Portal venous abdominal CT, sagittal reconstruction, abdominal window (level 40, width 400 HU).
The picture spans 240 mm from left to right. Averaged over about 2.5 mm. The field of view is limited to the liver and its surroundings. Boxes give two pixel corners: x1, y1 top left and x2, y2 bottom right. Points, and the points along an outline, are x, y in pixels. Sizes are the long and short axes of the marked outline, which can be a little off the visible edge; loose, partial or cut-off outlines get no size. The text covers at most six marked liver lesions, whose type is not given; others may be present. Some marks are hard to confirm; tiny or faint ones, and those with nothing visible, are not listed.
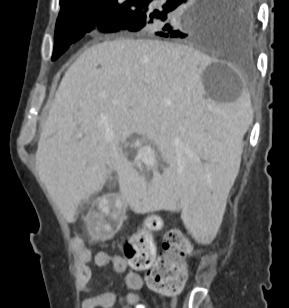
FINDINGS: This plane shows two marked liver lesions. (1) 37 x 32 mm rounded hypoattenuating mass in the right lobe, toward the back, outline 216,61 220,61 221,63 225,63 232,67 242,81 242,89 238,97 235,100 228,101 227,103 218,103 217,101 208,97 206,95 202,82 203,71 207,66 212,63 215,63. (2) 3 mm hypoattenuating lesion in the right liver lobe, anteriorly, within x1=97 y1=65 x2=100 y2=68. Lesion 2 is too small to characterize. Lesion 1 is hypoattenuating to the liver parenchyma by about 75 HU (25 versus 100 HU). It is well defined.
Impression: Multiple liver lesions in the right lobe, up to 3.7 cm here.